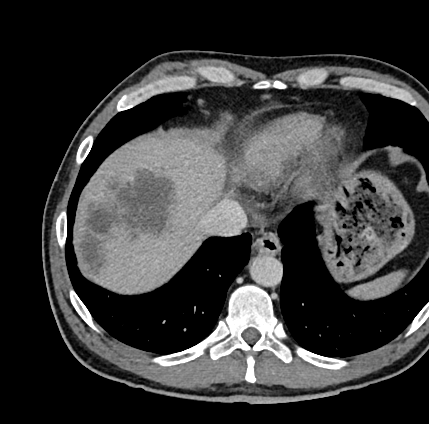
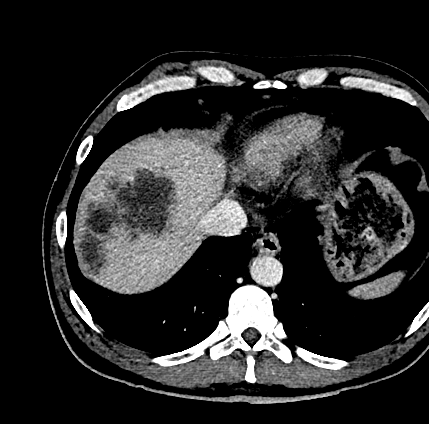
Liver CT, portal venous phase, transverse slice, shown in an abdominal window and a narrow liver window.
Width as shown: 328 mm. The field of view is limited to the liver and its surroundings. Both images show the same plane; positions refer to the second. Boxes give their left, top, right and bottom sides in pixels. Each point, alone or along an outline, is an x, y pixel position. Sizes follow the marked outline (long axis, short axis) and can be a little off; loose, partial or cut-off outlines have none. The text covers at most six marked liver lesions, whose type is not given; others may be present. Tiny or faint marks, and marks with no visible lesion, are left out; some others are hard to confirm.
- Findings: Hypoattenuating lesion mainly in the right lobe, about 94 x 56 mm overall.
- Appearance: Its attenuation is about 30 HU; the adjacent liver is about 85 HU. It could be a cluster of lesions or two adjacent lesions that have merged.
- Position: (138, 169) (157, 172) (172, 182) (175, 205) (168, 228) (158, 236) (144, 235) (135, 240) (118, 229) (113, 231) (102, 243) (101, 267) (90, 272) (79, 246) (87, 229) (87, 207) (91, 203) (107, 204) (111, 196) (109, 185) (131, 181).
- Impression: Hypoattenuating lesion, 9.4 cm, mainly in the right lobe.